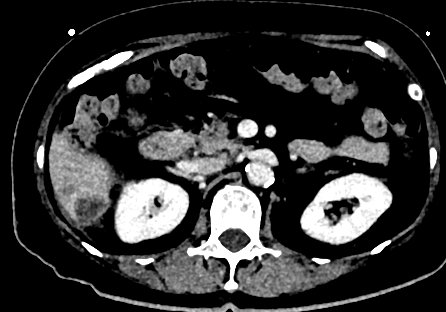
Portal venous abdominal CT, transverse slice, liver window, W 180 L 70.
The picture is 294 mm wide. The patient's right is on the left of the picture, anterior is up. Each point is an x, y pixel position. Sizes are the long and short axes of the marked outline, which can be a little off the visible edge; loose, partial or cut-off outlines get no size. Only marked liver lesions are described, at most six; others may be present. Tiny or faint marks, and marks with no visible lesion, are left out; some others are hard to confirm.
This slice shows two marked liver lesions. (1) Round hypoattenuating, poorly enhancing lesion in the right liver lobe, posteriorly, subcapsular, at (88, 210). This slice passes near its lower end. (2) 1.0 x 0.8 cm hypoattenuating lesion in the right liver lobe, at (68, 189). Lesion 1's attenuation is about 35 HU; the adjacent liver is about 90 HU.